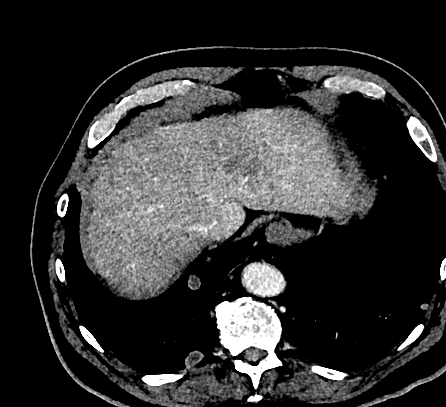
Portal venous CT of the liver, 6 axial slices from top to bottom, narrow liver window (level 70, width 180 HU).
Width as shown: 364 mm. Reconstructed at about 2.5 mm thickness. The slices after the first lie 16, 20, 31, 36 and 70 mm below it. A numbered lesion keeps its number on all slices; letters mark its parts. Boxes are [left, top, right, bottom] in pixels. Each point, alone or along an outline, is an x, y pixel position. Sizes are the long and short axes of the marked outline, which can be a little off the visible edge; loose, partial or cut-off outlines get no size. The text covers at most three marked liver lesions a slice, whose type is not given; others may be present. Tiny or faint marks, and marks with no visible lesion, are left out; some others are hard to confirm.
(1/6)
(1) A faintly hypoattenuating lesion is seen in the left lobe. It is hypoattenuating to the liver parenchyma by about 10 HU (75 versus 85 HU). Position: (237, 154).
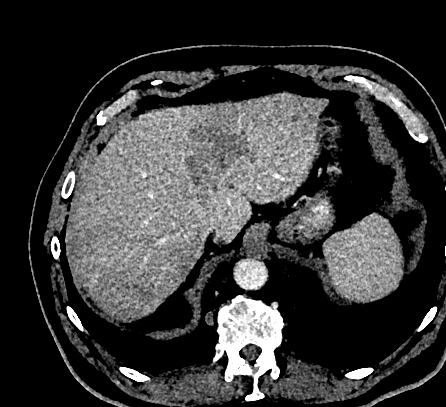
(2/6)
This slice shows at least two marked liver lesions. (1) Lobulated hypoattenuating lesion mostly in the left hepatic lobe, 64 x 57 mm overall, within [185, 111, 254, 188]. (2) 6 mm hypoattenuating lesion in the left liver lobe, within [291, 115, 297, 121]. Lesion 1 measures about 65 HU against about 85 HU in the liver around it. Its outline is notched, as when neighboring lesions touch.
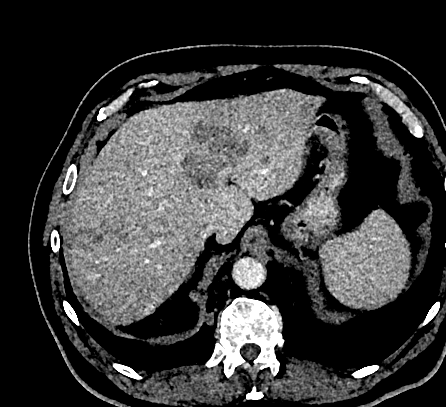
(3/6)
At least three marked liver lesions are seen on this slice. (1) 65 x 50 mm hypoattenuating mass mostly in the left hepatic lobe, within [181, 113, 249, 188]. (3) 6 mm hypoattenuating lesion in the right hepatic lobe, within [95, 235, 102, 241]. (4) Hypoattenuating lesion, 4 mm, in the left lobe, within [264, 158, 267, 161]. At this size, lesions 3 and 4 are too small to characterize. Lesion 1 measures about 65 HU against about 85 HU in the liver around it.
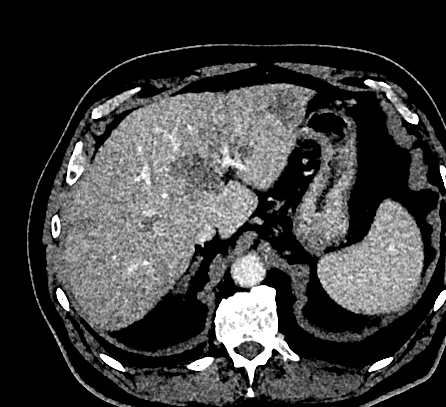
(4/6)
Two focal liver lesions are marked on this slice. (1) Large hypoattenuating lesion, mainly in the left lobe, at (198, 167). (2) Rounded hypoattenuating focal lesion, 28 x 27 mm, in the left lobe, within [267, 91, 300, 124]. Lesion 1 measures about 65 HU against about 90 HU in the liver around it. It may consist of adjoining lesions.
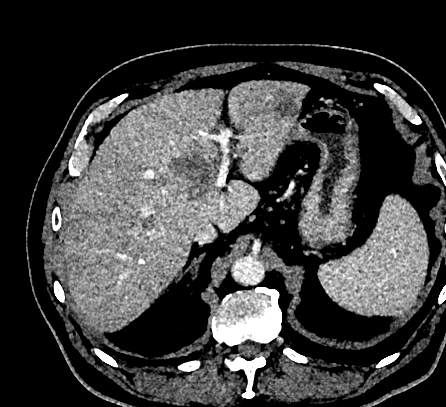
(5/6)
There are four marked areas on this slice; they are parts of three liver lesions. (1a) Lobulated hypoattenuating, poorly enhancing part in the liver, 47 x 40 mm overall, within [170, 142, 217, 198]. (2) Hypoattenuating lesion in the left hepatic lobe, at (284, 107). (5) Hypoattenuating lesion, 8 x 6 mm, in the right liver lobe, within [142, 220, 150, 227]. Lesion 5 is too small to characterize. Part 1a measures about 60 HU against about 90 HU in the liver around it. Its outline is notched, as when neighboring lesions touch.
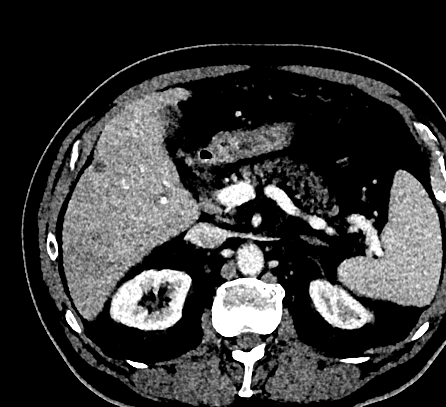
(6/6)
(6) This slice shows a rounded hypoattenuating lesion in the right hepatic lobe, about 11 x 10 mm. It is hypoattenuating to the liver parenchyma by about 50 HU (35 versus 85 HU). Its bounding box is [93, 161, 104, 172].
Summary: Six marked liver lesions are seen on these slices in both lobes.